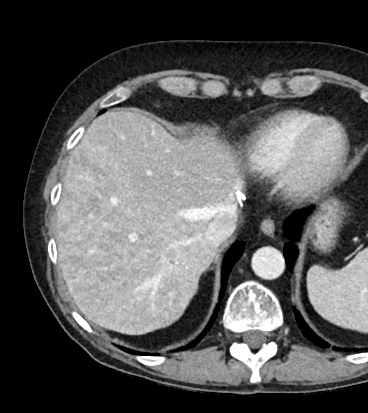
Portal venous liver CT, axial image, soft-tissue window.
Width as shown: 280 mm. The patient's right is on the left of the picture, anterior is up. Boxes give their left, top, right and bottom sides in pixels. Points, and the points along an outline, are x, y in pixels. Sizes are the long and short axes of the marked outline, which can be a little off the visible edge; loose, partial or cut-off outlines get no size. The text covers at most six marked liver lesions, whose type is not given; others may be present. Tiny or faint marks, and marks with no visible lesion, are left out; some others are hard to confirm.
- Findings: There is a hypoattenuating lesion in the right lobe, measuring about 17 x 13 mm.
- Appearance: It measures about 105 HU against about 125 HU in the liver around it.
- Position: Its bounding box is left=79, top=198, right=99, bottom=214.
- Impression: Hypoattenuating lesion in the right lobe, 1.7 cm on this slice.